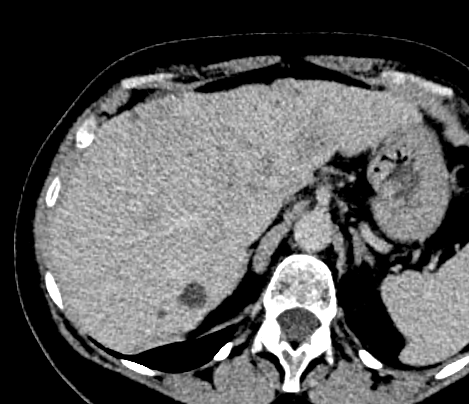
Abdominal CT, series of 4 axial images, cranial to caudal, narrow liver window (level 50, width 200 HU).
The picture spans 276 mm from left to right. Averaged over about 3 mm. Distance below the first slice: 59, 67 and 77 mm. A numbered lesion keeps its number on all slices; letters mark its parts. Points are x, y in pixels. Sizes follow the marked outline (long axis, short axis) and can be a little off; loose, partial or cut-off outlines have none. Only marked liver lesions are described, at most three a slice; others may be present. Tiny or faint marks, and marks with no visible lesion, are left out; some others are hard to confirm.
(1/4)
At least four marked liver lesions are seen on this slice. (1) Mildly hypoattenuating focal lesion in the left liver lobe, at (312, 137). It is larger on the slices below. (2) 17 x 15 mm round hypoattenuating focal lesion in the right lobe, posteriorly, at (194, 295). (3) Hypoattenuating lesion, in the liver, at (267, 166). Lesion 1 measures about 65 HU against about 80 HU in the liver around it.
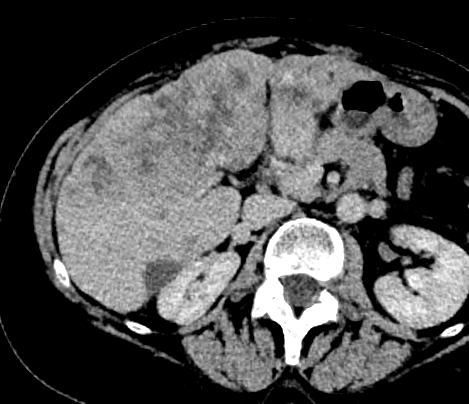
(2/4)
There are at least three marked areas on this slice; they are parts of at least two liver lesions. (4a) Large hypoattenuating part, mostly in the right hepatic lobe, at (214, 110). (4b) Heterogeneous part, in the left hepatic lobe, subcapsular, at (297, 89). (5) Hypoattenuating lesion, 5 mm, in the right lobe, at (161, 214). At this size, lesion 5 is too small to characterize. Part 4a's attenuation is about 55 HU; the adjacent liver is about 75 HU.
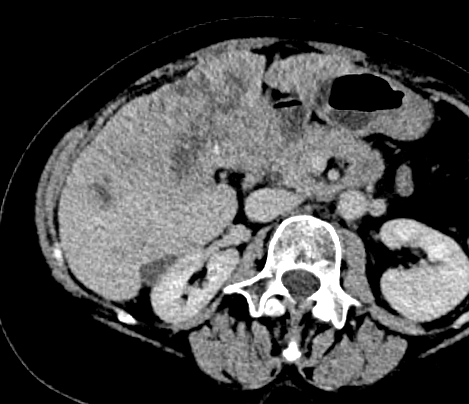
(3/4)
This slice shows at least two marked areas that join into one lesion outside it. (4a) Large slightly hypoattenuating part, in the liver, at (180, 126). (4b) 21 x 17 mm hypoattenuating part in the right hepatic lobe, at (103, 190). Part 4a is hypoattenuating to the liver parenchyma by about 15 HU (55 versus 70 HU). It may consist of adjoining lesions.
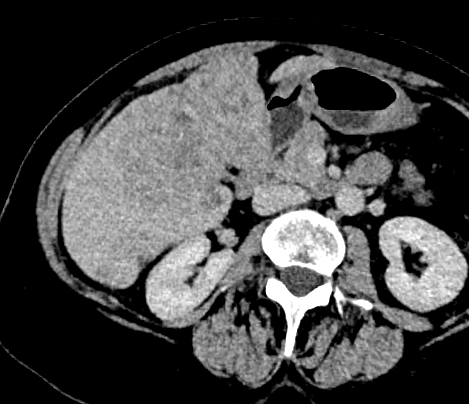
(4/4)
(6) This slice shows a hypoattenuating lesion in the right lobe, toward the back, about 7 mm. At this size it is too small to characterize. Position: (101, 273).
Conclusion: These slices show seven marked liver lesions in both lobes.